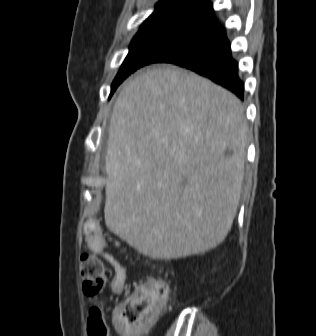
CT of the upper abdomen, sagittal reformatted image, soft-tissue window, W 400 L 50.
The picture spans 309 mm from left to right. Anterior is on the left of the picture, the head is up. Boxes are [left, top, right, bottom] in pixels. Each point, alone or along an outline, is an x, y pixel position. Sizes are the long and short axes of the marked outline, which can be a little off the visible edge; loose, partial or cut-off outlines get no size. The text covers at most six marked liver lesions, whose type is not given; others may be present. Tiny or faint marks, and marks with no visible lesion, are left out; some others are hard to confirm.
This plane shows a hypoattenuating focal lesion in the right hepatic lobe, about 1.1 x 0.9 cm. It measures about 15 HU against about 70 HU in the liver around it. It is well defined. Its bounding box is [224, 147, 232, 157].